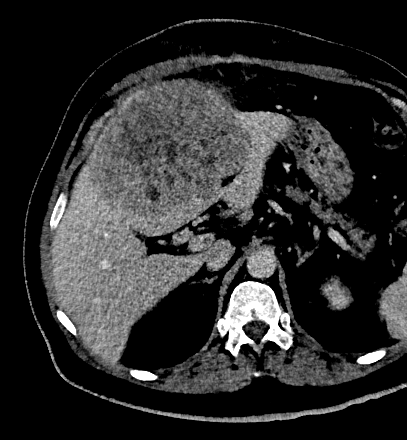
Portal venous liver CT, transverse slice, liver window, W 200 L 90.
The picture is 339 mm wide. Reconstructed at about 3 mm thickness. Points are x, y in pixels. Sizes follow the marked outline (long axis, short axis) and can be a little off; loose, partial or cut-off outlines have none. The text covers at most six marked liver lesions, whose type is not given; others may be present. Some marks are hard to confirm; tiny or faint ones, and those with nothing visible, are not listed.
Hypoattenuating lesion in the liver, about 135 by 101 mm. It is hypoattenuating to the liver parenchyma by about 30 HU (65 versus 95 HU).